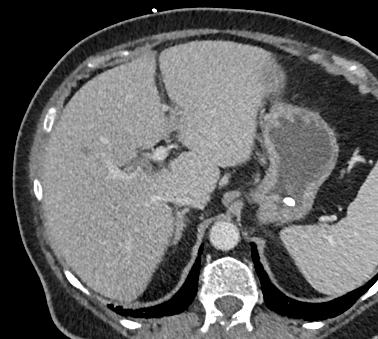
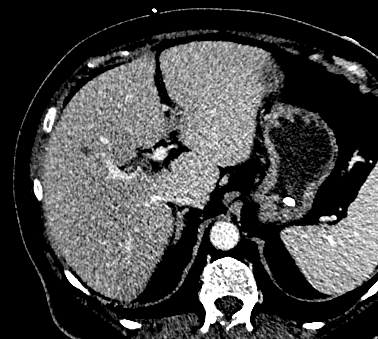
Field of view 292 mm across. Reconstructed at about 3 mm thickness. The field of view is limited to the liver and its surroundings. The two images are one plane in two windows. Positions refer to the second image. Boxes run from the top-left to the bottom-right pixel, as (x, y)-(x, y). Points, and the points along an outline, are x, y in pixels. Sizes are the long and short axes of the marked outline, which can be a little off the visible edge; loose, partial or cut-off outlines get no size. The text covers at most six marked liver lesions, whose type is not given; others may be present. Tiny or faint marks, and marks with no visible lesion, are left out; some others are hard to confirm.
CT of the upper abdomen, portal venous phase, axial slice, shown in an abdominal window and a narrow liver window.
{"findings": "There is a hypoattenuating focal lesion in the right lobe. This slice passes near its lower end.", "position": "(86, 149).", "impression": "Hypoattenuating focal lesion in the right lobe on this slice."}